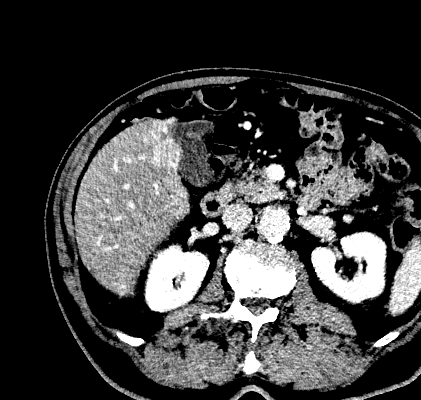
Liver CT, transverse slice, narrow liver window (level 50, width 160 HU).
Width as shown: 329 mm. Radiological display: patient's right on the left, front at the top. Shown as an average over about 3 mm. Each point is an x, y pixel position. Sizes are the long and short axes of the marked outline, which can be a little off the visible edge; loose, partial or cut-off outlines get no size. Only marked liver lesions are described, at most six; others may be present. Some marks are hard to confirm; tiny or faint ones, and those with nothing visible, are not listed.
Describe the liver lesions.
This slice shows a hyperattenuating lesion in the liver.
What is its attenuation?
It is hyperattenuating to the liver parenchyma by about 25 HU (95 versus 70 HU).
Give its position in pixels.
It lies at (165, 153).